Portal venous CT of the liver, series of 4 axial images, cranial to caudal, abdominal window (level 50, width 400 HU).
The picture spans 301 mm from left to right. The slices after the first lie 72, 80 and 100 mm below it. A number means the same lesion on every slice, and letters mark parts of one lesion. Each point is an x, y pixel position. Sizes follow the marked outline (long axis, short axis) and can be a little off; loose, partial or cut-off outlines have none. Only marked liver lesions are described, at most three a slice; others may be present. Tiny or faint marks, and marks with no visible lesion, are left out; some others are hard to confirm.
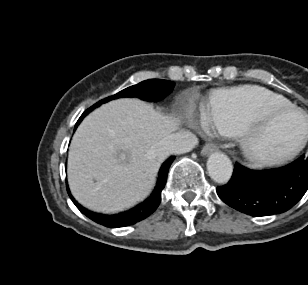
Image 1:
Two focal liver lesions are marked on this slice. (1) 20 x 18 mm rounded hypoattenuating focal lesion in the right liver lobe, at (123, 156). (2) 5 mm hypoattenuating lesion in the right hepatic lobe, posteriorly, at (94, 179). Lesion 2 is too small to characterize. Lesion 1 is hypoattenuating to the liver parenchyma by about 30 HU (75 versus 105 HU).
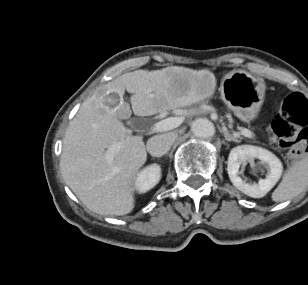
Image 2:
(3) There is a hypoattenuating mass mostly in the left hepatic lobe, measuring about 58 x 29 mm overall. Its attenuation is about 85 HU; the adjacent liver is about 110 HU. Its outline is notched, as when neighboring lesions touch.
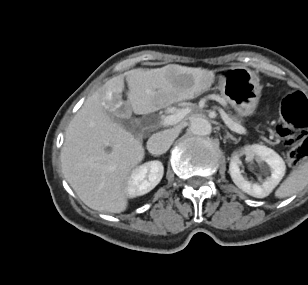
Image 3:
Three marked liver lesions are seen on this slice. (3) Hypoattenuating lesion in the liver, 48 x 26 mm overall, at (180, 82). (4) Nearly isoattenuating lesion, in the right lobe, toward the front, at (112, 100). (5) 7 mm hypoattenuating lesion in the right lobe, at (108, 149). Lesion 3 measures about 85 HU against about 110 HU in the liver around it. It may consist of adjoining lesions.
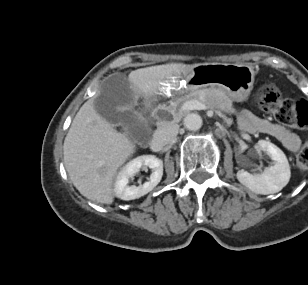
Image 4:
(6) This slice shows a hypoattenuating focal lesion in the right liver lobe, about 13 x 12 mm. It measures about 80 HU against about 105 HU in the liver around it. Position: (103, 170).
Summary: These slices show six marked liver lesions in both lobes. The largest spans 60 mm transverse, 39 mm anteroposterior and 48 mm craniocaudal, volume about 29 mL.